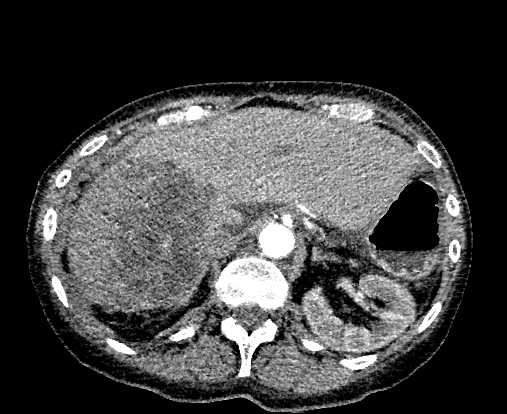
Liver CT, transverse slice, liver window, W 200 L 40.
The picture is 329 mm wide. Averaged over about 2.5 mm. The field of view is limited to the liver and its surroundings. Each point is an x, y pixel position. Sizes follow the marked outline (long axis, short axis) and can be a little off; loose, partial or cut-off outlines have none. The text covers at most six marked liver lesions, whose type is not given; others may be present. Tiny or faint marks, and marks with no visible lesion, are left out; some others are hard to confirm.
{"findings": "A large lobulated mass is seen mainly in the right lobe.", "appearance": "Its outline is notched, as when neighboring lesions touch.", "position": "It lies at (160, 212).", "impression": "Large lobulated mass mainly in the right lobe on this slice."}